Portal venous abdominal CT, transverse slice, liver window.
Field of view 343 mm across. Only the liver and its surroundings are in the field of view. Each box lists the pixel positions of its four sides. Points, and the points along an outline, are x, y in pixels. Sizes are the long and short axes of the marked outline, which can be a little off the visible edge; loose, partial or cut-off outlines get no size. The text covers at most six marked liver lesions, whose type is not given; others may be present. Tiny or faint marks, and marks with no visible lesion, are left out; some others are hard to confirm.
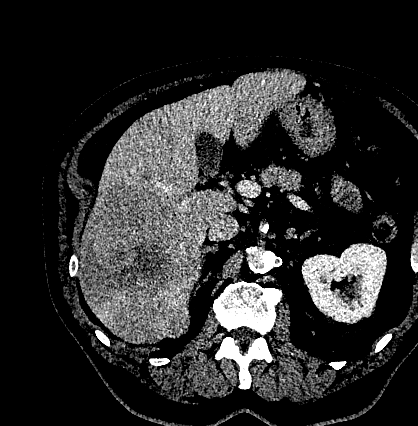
- Findings: Mildly hypoattenuating mass mostly in the right hepatic lobe, about 104 by 93 mm.
- Appearance: It is hypoattenuating to the liver parenchyma by about 15 HU (70 versus 85 HU).
- Position: (122, 184) (146, 188) (166, 203) (169, 212) (184, 233) (187, 245) (186, 258) (194, 263) (195, 270) (191, 276) (174, 284) (162, 294) (149, 299) (132, 300) (110, 292) (105, 299) (94, 303) (86, 295) (82, 272) (84, 254) (96, 225) (94, 216) (102, 203) (104, 193).
- Impression: Mildly hypoattenuating mass, 10.4 cm, mostly in the right hepatic lobe.